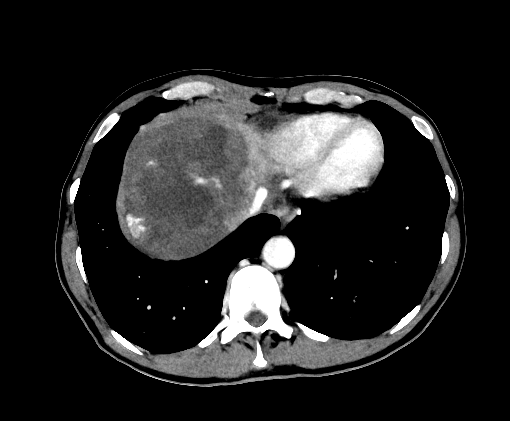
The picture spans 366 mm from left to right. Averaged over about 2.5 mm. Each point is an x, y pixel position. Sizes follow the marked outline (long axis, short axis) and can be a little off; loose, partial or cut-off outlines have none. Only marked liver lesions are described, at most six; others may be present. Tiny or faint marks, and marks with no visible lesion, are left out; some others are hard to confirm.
CT abdomen, portal venous phase, axial image, narrow liver window (level 70, width 180 HU).
- Findings: This slice shows a hypoattenuating lesion in the liver, abutting the liver capsule, about 113 x 91 mm.
- Appearance: Its attenuation is about 45 HU; the adjacent liver is about 75 HU.
- Impression: Hypoattenuating lesion in the liver, up to 11.3 cm here.